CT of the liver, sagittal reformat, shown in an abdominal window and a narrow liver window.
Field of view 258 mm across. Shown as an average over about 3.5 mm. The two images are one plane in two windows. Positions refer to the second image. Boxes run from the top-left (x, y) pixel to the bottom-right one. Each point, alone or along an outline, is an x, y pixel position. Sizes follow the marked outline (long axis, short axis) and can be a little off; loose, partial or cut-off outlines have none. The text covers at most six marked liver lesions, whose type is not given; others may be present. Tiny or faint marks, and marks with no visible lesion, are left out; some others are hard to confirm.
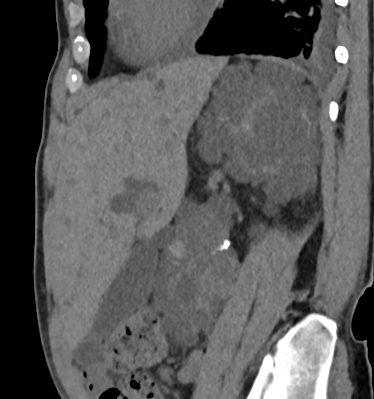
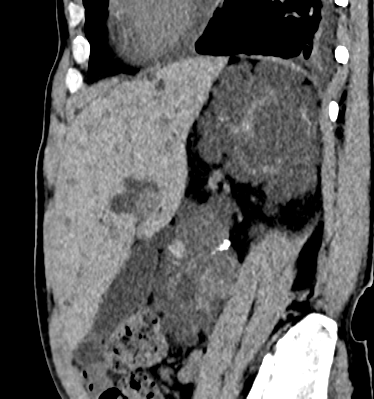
Description: This plane shows three marked liver lesions. (1) Hypoattenuating lesion in the liver, at (140, 198). (2) 7 mm hypoattenuating focal lesion in the liver, within (156, 80) to (164, 89). (3) 4 mm hypoattenuating lesion in the liver, within (65, 302) to (69, 305). Lesions 2 and 3 are too small to characterize. Lesion 1 measures about 25 HU against about 55 HU in the liver around it.
Summary: Multiple liver lesions. All are hypoattenuating to the liver.